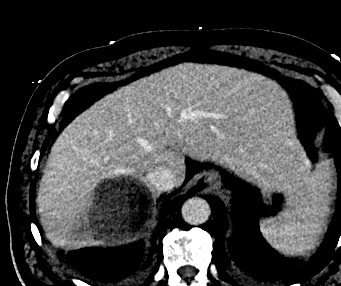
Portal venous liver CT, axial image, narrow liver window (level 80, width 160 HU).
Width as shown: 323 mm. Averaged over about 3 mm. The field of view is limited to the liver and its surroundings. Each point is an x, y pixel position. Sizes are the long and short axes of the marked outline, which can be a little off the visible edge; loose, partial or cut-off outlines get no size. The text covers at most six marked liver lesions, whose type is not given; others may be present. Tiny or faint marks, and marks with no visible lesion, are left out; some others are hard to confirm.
FINDINGS: There is a round hypoattenuating lesion mostly in the right hepatic lobe, measuring about 72 x 68 mm. Its attenuation is about 30 HU; the adjacent liver is about 90 HU.
Conclusion: Round hypoattenuating lesion mostly in the right hepatic lobe, 7.2 cm on this slice.